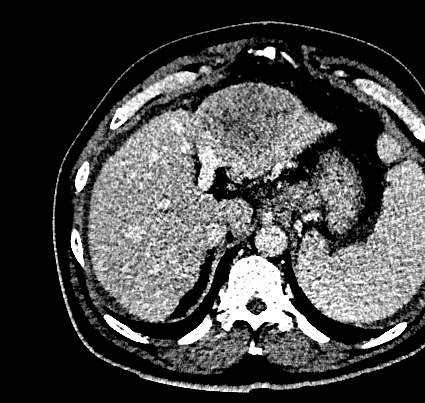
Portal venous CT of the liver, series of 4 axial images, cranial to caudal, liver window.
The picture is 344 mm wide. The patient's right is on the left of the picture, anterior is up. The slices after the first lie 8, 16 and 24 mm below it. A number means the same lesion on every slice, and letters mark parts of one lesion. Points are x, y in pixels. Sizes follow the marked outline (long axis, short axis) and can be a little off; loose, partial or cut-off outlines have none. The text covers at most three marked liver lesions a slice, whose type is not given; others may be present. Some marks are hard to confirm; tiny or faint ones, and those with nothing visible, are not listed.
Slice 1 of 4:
(1) This slice shows an ovoid hypoattenuating lesion in the left lobe, abutting the liver capsule, about 77 x 58 mm. It measures about 75 HU against about 100 HU in the liver around it.
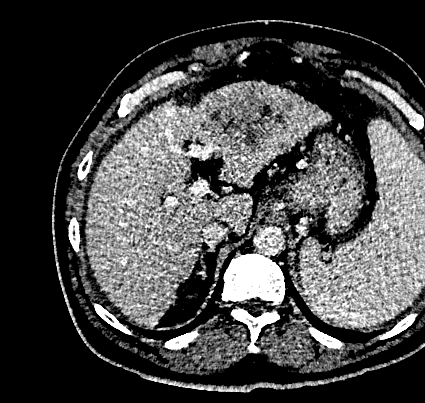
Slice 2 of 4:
(1) This slice shows an oval hypoattenuating lesion in the left lobe, about 74 x 56 mm. It is hypoattenuating to the liver parenchyma by about 25 HU (75 versus 100 HU). It is partially enhancing, ranging from about 30 to 110 HU.
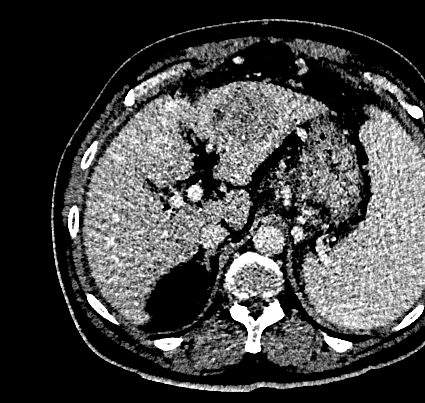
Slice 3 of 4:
(1) There is a hypoattenuating mass lesion in the left hepatic lobe, measuring about 55 x 51 mm. It is hypoattenuating to the liver parenchyma by about 20 HU (80 versus 100 HU). Location on the image: (245, 116).
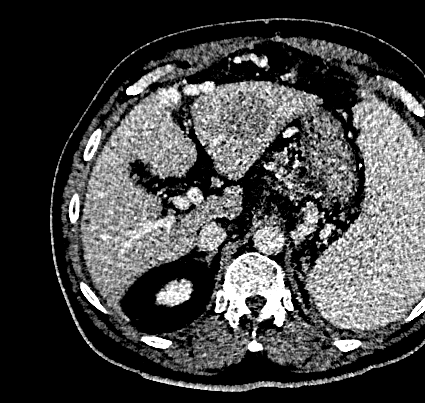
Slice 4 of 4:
This slice shows two marked liver lesions. (1) Round hypoattenuating lesion, 46 x 44 mm, in the left liver lobe, at (246, 116). (2) Hypoattenuating lesion, 5 mm, in the right liver lobe, at (87, 222). At this size, lesion 2 is too small to characterize. Lesion 1 measures about 80 HU against about 100 HU in the liver around it.
Impression: Two marked liver lesions are seen on these slices in both lobes. The largest spans 78 mm transverse, 61 mm anteroposterior and 65 mm craniocaudal, volume about 130 mL.